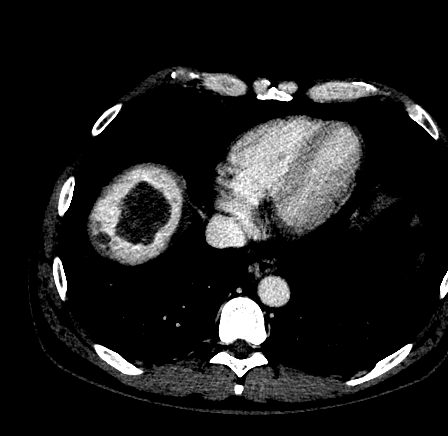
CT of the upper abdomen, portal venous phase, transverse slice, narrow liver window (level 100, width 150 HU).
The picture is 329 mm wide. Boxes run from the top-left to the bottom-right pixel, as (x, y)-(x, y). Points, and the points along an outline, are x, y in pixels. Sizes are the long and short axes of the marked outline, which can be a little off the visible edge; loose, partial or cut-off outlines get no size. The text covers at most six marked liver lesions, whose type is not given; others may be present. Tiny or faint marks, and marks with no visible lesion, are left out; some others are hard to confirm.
FINDINGS: This slice shows two marked areas that join into one lesion outside it. (1a) Rounded hypoattenuating part mainly in the right lobe, at (142, 212). This slice passes near its upper end. (1b) Hypoattenuating, poorly enhancing part in the right liver lobe, at (102, 237). This slice passes near its upper end. Part 1a is hypoattenuating to the liver parenchyma by about 100 HU (30 versus 130 HU). It is well defined.